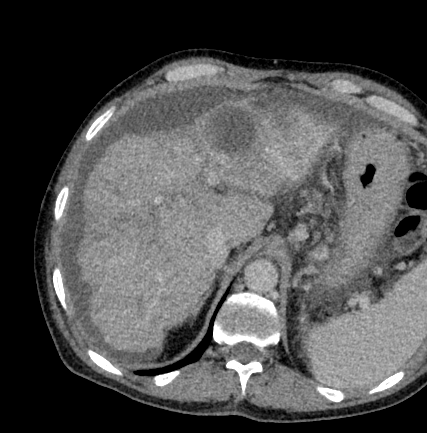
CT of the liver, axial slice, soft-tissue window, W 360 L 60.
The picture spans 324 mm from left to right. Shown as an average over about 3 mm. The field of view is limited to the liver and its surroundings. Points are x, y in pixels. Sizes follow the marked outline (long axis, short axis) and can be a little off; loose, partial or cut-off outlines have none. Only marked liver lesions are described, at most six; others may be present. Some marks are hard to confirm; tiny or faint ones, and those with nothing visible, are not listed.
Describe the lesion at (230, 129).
Round hypoattenuating mass in the left liver lobe, about 41 x 38 mm. It is hypoattenuating to the liver parenchyma by about 45 HU (25 versus 70 HU).
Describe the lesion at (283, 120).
Hypoattenuating lesion in the left lobe. It is larger on the slices below. Its attenuation is about 45 HU; the adjacent liver is about 80 HU.